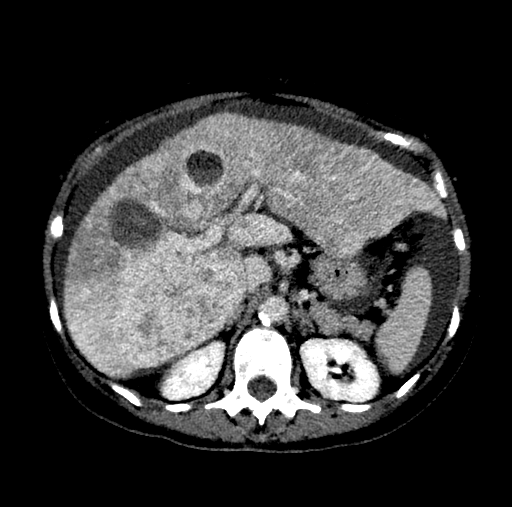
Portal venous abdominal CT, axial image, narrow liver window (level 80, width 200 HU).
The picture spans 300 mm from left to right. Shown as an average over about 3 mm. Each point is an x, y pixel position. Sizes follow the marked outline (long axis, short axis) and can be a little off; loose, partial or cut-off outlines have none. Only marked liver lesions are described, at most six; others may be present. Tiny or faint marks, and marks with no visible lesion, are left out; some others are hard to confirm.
This slice shows at least three marked liver lesions. (1) Poorly enhancing, hypoattenuating lesion, mainly in the right lobe, at (131, 224). (2) Round hypoattenuating lesion, 22 by 20 mm, in the liver, at (204, 168). (3) Slightly hypoattenuating focal lesion in the right lobe, at (88, 263). This slice passes near its lower end. Lesion 1's attenuation is about 40 HU; the adjacent liver is about 95 HU.